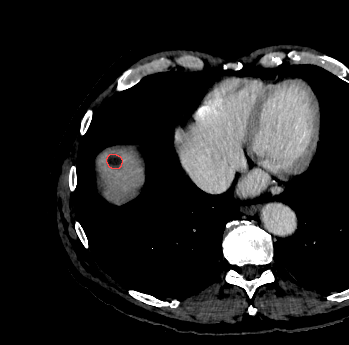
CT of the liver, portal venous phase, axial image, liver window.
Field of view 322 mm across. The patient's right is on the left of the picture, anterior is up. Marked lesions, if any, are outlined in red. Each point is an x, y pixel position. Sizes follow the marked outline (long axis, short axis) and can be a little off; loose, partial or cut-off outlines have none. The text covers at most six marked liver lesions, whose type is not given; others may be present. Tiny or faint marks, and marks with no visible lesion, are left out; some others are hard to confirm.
Hypoattenuating lesion in the right lobe, about 14 x 12 mm. Its attenuation is about 20 HU; the adjacent liver is about 95 HU. Its margin is well defined.